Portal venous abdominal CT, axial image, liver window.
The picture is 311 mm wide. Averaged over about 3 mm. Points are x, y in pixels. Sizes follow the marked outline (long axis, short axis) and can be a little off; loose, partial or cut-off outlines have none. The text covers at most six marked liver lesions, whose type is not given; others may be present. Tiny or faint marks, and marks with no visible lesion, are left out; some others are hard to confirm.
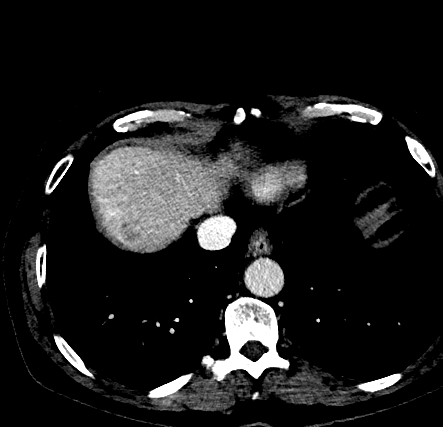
Description: Hypoattenuating focal lesion in the right liver lobe. Position: (130, 235).
Impression: Hypoattenuating focal lesion in the right liver lobe.